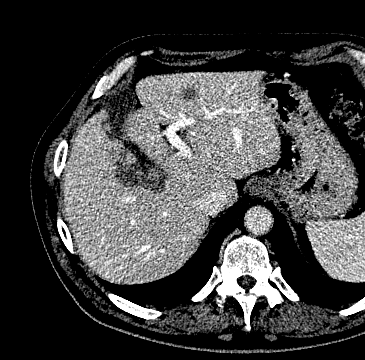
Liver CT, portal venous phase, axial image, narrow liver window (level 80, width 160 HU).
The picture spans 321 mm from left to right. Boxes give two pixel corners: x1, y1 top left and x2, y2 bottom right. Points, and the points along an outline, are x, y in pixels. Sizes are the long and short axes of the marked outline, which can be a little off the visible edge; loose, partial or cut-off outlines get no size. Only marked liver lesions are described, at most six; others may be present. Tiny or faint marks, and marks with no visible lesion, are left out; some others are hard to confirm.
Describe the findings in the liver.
Two focal liver lesions are marked on this slice. (1) Lobulated hypoattenuating, poorly enhancing lesion, in the right liver lobe, at (133, 175). This slice passes near its lower end. (2) Round hypoattenuating, poorly enhancing lesion, 13 by 11 mm, in the left liver lobe, outline 189,87 195,90 196,95 192,99 185,99 183,97 183,91.
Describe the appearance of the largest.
Lesion 1 measures about 50 HU against about 90 HU in the liver around it. It may consist of adjoining lesions.